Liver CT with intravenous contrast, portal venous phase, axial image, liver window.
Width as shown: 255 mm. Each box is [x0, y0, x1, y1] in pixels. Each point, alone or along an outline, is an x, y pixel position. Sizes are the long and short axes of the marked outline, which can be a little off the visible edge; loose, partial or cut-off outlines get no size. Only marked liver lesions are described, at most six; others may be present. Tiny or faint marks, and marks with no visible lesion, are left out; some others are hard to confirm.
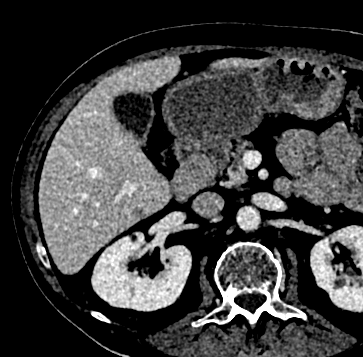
There is a hypoattenuating focal lesion in the right lobe, measuring about 8 mm. Its edge follows 136,208 143,209 142,216 136,216 133,214 133,211.